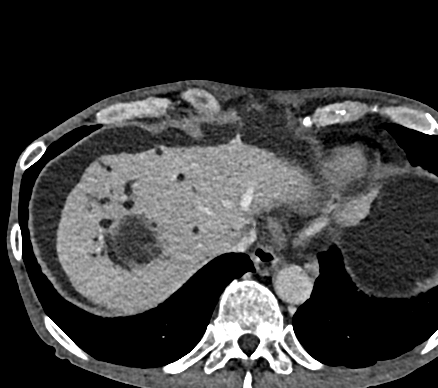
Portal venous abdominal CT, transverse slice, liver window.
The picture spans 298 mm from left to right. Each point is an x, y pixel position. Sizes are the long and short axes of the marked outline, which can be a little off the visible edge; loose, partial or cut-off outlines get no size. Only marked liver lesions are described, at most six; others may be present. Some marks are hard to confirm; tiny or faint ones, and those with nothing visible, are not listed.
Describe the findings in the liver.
A rounded hypoattenuating lesion is seen in the right liver lobe; it measures about 3.8 x 3.6 cm on this slice.
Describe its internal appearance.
It is hypoattenuating to the liver parenchyma by about 65 HU (30 versus 95 HU).